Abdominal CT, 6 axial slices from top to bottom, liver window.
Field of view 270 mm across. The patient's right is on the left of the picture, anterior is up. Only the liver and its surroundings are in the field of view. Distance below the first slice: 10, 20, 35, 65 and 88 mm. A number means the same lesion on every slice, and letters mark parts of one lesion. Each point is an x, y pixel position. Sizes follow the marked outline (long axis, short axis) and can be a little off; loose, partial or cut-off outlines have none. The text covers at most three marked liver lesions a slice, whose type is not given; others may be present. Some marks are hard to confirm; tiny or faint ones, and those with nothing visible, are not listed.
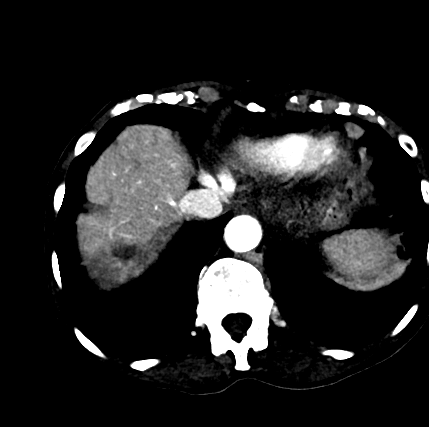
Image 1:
(1) An oval hypoattenuating lesion is seen in the right hepatic lobe. It is larger on the slices below. It is hypoattenuating to the liver parenchyma by about 50 HU (65 versus 115 HU). Location on the image: (123, 252).
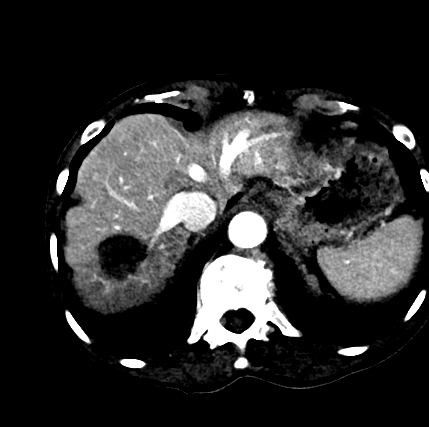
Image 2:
(1) This slice shows a round hypoattenuating lesion in the right hepatic lobe, about 3.4 x 2.8 cm. Its attenuation is about 45 HU; the adjacent liver is about 120 HU. It is well defined.
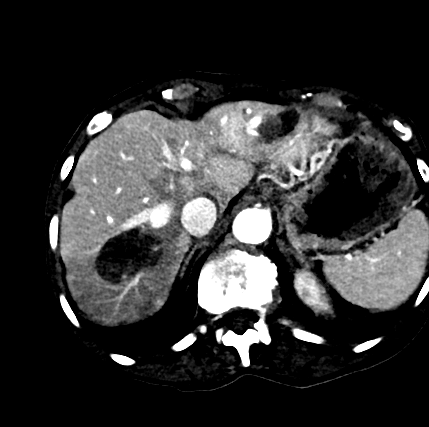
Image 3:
Two marked liver lesions are seen on this slice. (1) Oval hypoattenuating mass, 4.4 x 2.8 cm, in the right lobe, at (122, 257). (2) 2.7 x 1.6 cm hypoattenuating lesion in the left liver lobe, at (273, 127). Lesion 1 measures about 50 HU against about 110 HU in the liver around it. Its margin is well defined.
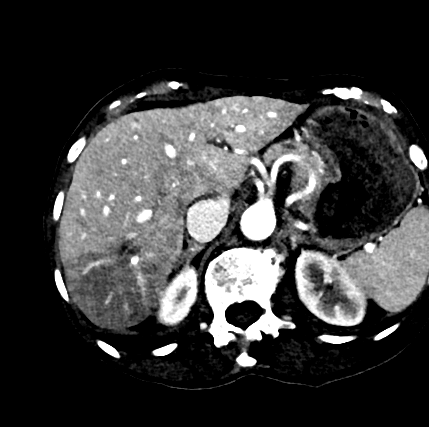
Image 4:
(1) There is a hypoattenuating focal lesion in the right lobe. This slice passes near its lower end. It is hypoattenuating to the liver parenchyma by about 45 HU (75 versus 120 HU). Position: (125, 250).
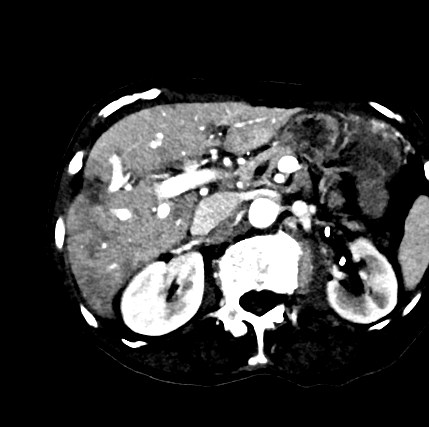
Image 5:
(3) A round hypoattenuating lesion is seen in the liver; it measures about 1.8 x 1.6 cm on this slice. It is hypoattenuating to the liver parenchyma by about 45 HU (80 versus 125 HU).
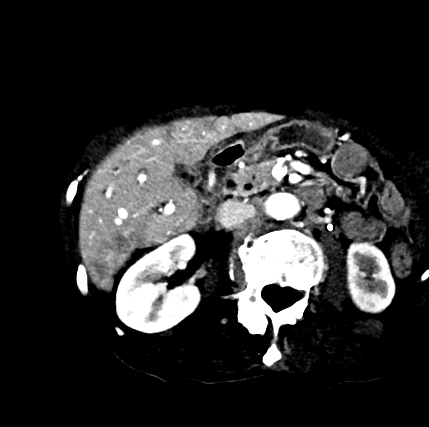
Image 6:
Two marked liver lesions are seen on this slice. (4) 1.0 x 0.9 cm rounded hypoattenuating lesion in the right lobe, at (120, 244). (5) 1.0 x 0.8 cm round hypoattenuating lesion in the right liver lobe, posteriorly, at (100, 267). Lesion 4 is hypoattenuating to the liver parenchyma by about 25 HU (105 versus 130 HU).
Impression: These slices show five marked liver lesions in both lobes. The largest has a longest axial diameter of 44 mm over all slices, spans 38 mm from top to bottom and holds about 25 mL.